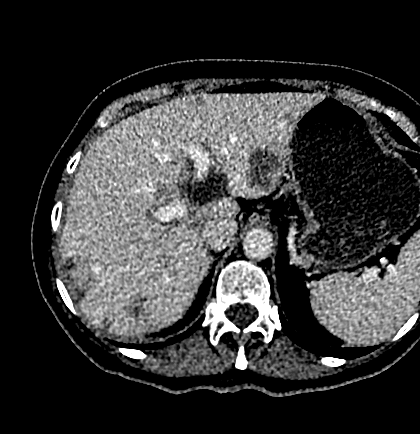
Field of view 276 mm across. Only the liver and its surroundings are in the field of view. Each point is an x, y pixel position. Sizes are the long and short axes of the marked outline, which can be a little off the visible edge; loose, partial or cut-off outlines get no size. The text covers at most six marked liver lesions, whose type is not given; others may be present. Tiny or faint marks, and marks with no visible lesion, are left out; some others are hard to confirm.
CT of the upper abdomen, portal venous phase, transverse slice, narrow liver window (level 90, width 180 HU).
{"findings": "Five focal liver lesions are marked on this slice. (1) Lobulated hypoattenuating mass in the liver, at (197, 192). (2) Round hypoattenuating lesion, 28 by 24 mm, mainly in the left lobe, at (265, 167). (3) Round hypoattenuating lesion, 13 by 11 mm, in the right lobe, posteriorly, at (139, 306). (4) 7 mm hypoattenuating focal lesion in the right lobe, posteriorly, at (79, 293). (5) 7 mm hypoattenuating lesion in the right liver lobe, at (69, 266). Lesions 4 and 5 are too small to characterize.", "appearance": "Lesion 1 measures about 40 HU against about 105 HU in the liver around it. It enhances only in part, measuring from about 0 to 95 HU. Its outline is notched, as when neighboring lesions touch.", "impression": "Multiple liver lesions in both lobes. All are hypoattenuating to the liver."}